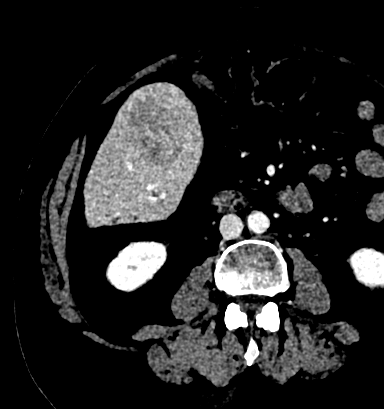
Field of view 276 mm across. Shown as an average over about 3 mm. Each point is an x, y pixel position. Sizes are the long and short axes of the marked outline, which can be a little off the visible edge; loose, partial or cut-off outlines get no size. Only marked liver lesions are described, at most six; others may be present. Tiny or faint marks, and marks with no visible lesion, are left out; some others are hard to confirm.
CT of the upper abdomen, portal venous phase, axial slice, liver window, W 150 L 80.
FINDINGS: A slightly hypoattenuating lesion is seen in the liver. It is larger on the slices above. It is hypoattenuating to the liver parenchyma by about 15 HU (85 versus 100 HU). Location on the image: (155, 127).
IMPRESSION: Slightly hypoattenuating lesion in the liver on this slice.